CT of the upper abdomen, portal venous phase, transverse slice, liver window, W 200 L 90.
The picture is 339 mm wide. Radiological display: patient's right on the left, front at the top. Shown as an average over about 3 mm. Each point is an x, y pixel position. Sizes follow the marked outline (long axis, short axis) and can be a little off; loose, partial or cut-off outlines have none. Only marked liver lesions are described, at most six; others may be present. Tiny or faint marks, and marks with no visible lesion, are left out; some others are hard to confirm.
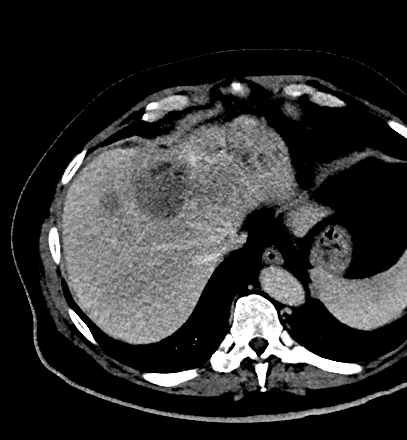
Findings: One marked liver lesion appears as two separate parts on this slice. (1a) Heterogeneously enhancing part, 134 by 64 mm, in the liver, at (207, 166). (1b) Round hypoattenuating part, 18 by 18 mm, in the right lobe, at (112, 201). Part 1a ranges from about 45 to 110 HU.